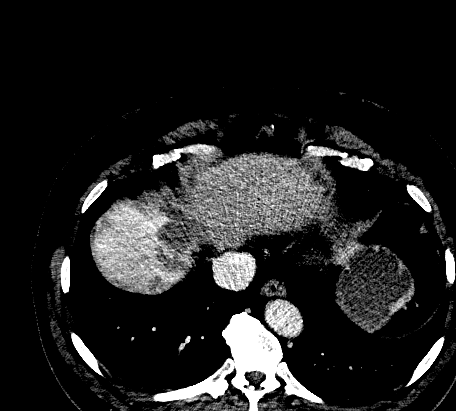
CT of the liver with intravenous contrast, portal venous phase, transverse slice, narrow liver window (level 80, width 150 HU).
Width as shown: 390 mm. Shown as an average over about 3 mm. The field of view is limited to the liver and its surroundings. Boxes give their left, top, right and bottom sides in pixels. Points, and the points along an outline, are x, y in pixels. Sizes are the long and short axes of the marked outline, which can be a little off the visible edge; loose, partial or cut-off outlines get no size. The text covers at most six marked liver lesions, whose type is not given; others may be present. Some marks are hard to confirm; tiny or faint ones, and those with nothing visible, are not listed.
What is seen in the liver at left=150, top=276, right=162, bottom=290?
Hypoattenuating lesion in the right lobe, toward the back, about 13 by 11 mm. It measures about 65 HU against about 100 HU in the liver around it.
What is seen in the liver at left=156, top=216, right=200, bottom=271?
Hypoattenuating lesion in the liver, about 49 by 34 mm. It is hypoattenuating to the liver parenchyma by about 35 HU (60 versus 95 HU). It enhances only in part, measuring from about 30 to 95 HU.
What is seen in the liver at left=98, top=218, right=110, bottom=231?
Rounded hypoattenuating focal lesion in the right lobe, about 12 by 10 mm. Its attenuation is about 80 HU; the adjacent liver is about 105 HU.